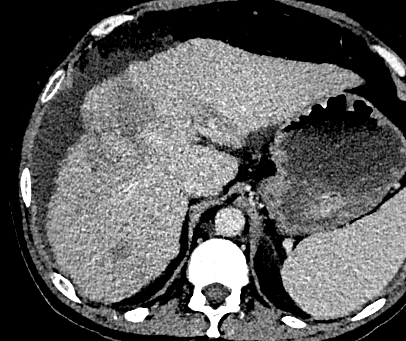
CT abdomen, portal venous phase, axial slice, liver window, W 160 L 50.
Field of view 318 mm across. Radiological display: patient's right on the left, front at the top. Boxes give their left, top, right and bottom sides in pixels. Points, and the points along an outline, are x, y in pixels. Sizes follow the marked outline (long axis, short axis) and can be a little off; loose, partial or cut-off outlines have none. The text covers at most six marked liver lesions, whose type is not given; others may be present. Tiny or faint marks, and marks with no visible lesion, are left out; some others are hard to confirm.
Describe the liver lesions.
At least two marked liver lesions are seen on this slice. (1) Large slightly hypoattenuating mass lesion in the liver, at (120, 112). (2) 20 by 15 mm ovoid hypoattenuating lesion in the right hepatic lobe, posteriorly, within left=109, top=241, right=131, bottom=262.
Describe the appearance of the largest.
Lesion 1's attenuation is about 55 HU; the adjacent liver is about 70 HU.